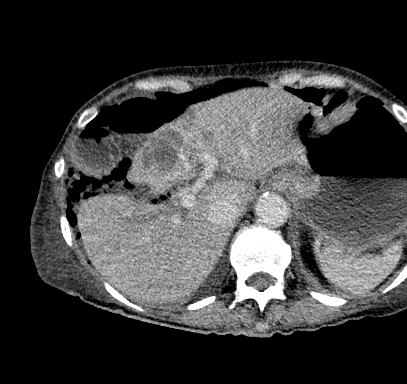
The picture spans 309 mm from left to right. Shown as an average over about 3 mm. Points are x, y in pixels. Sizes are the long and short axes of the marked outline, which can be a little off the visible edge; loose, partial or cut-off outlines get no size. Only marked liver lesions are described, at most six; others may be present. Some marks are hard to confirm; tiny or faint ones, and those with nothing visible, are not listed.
Abdominal CT, axial image, liver window.
On this image: A lobulated hypoattenuating lesion is seen mainly in the right lobe. It measures about 45 HU against about 70 HU in the liver around it. It could be a cluster of lesions or two adjacent lesions that have merged. It lies at (162, 152).
Conclusion: Lobulated hypoattenuating lesion mainly in the right lobe.